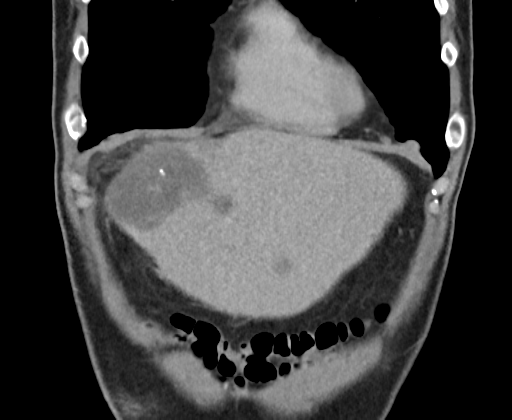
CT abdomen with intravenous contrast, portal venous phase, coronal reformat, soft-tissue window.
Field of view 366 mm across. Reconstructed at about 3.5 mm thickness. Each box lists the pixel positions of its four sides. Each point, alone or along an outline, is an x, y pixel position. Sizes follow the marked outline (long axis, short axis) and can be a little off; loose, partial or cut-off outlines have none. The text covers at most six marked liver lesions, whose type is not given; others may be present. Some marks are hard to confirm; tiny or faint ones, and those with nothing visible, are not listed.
Three focal liver lesions are marked on this plane. (1) 7.5 x 5.1 cm poorly enhancing, hypoattenuating mass in the liver, outline (147, 144) (172, 144) (198, 159) (206, 173) (208, 192) (202, 198) (188, 200) (167, 213) (157, 226) (141, 230) (115, 219) (108, 209) (107, 200) (111, 187) (122, 177) (122, 169) (127, 168) (128, 162) (136, 162). (2) Round poorly enhancing, hypoattenuating lesion, 1.7 x 1.6 cm, in the left liver lobe, outline (216, 194) (226, 194) (230, 197) (232, 206) (229, 213) (219, 214) (215, 212) (211, 200) (212, 197). (3) Hypoattenuating lesion, 1.4 x 1.3 cm, in the left hepatic lobe, outline (279, 257) (285, 257) (291, 263) (291, 268) (287, 273) (284, 273) (283, 275) (277, 273) (274, 269) (275, 260). Lesion 1 is hypoattenuating to the liver parenchyma by about 50 HU (40 versus 90 HU).